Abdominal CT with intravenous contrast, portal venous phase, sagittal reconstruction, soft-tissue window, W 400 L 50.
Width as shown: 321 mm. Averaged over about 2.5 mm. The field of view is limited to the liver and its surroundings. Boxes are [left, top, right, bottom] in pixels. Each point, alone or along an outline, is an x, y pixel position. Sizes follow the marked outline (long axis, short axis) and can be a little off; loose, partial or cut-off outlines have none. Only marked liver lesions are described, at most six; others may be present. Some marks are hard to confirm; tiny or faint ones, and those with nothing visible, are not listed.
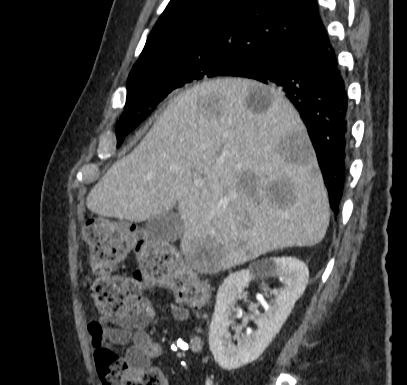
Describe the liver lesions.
This plane shows at least eight marked areas, which belong to at least three liver lesions. (1a) Lobulated poorly enhancing, hypoattenuating part, 50 x 25 mm overall, in the right lobe, toward the back, outline 242,171 253,172 259,177 262,185 271,180 279,179 280,177 287,177 293,184 295,196 294,202 286,207 274,206 269,202 264,191 261,189 259,191 260,202 258,204 254,203 250,198 239,193 236,189 237,176. (1b) 33 x 29 mm rounded hypoattenuating, poorly enhancing part in the right lobe, abutting the liver capsule, outline 204,236 210,236 215,238 218,242 222,243 227,248 225,264 221,269 214,271 213,273 205,273 204,271 200,271 194,268 191,264 188,255 191,241 195,238. (1c) 30 x 27 mm rounded poorly enhancing, hypoattenuating part in the right lobe, toward the back, abutting the liver capsule, outline 293,131 303,132 308,139 311,148 311,159 309,164 307,165 290,164 289,162 284,161 276,150 277,144 280,139 285,134. (2) Rounded hypoattenuating lesion, 26 x 23 mm, in the right lobe, outline 212,91 222,94 225,98 225,103 221,116 212,119 211,121 207,121 197,113 195,100 198,95 211,93. (3) Round hypoattenuating lesion, 24 x 24 mm, in the right hepatic lobe, subcapsular, outline 256,84 268,87 273,96 269,107 263,113 254,113 250,111 244,104 245,96 247,94 249,87. (1d) Hypoattenuating part, in the right lobe, at (246, 223).
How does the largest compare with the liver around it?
Part 1a measures about 55 HU against about 100 HU in the liver around it. Its outline is notched, as when neighboring lesions touch.